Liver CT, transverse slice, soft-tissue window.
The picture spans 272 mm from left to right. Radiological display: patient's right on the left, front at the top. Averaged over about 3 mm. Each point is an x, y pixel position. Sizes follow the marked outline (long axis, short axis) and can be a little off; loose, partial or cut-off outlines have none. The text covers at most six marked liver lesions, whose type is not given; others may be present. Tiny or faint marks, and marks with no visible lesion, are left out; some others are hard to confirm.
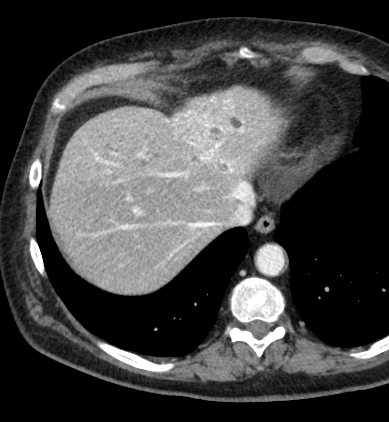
Description: There is a hypoattenuating focal lesion in the left liver lobe, measuring about 0.8 x 0.6 cm. At this size it is too small to characterize. Position: (236, 123).
IMPRESSION: Hypoattenuating focal lesion in the left liver lobe, up to 8 mm here.